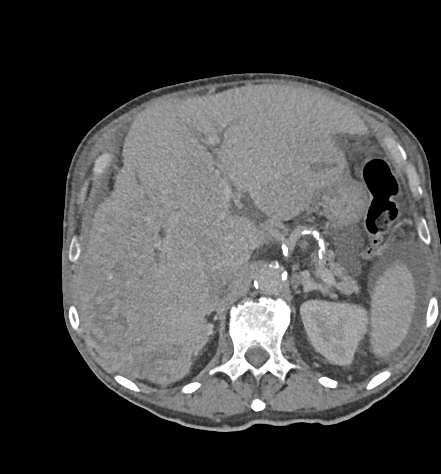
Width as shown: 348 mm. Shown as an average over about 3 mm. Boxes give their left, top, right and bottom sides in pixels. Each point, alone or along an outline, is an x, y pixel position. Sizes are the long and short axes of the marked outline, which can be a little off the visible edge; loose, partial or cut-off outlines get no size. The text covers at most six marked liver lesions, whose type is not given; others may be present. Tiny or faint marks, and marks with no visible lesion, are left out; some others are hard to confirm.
CT of the liver, transverse slice, soft-tissue window, W 400 L 40.
- Findings: This slice shows at least four marked areas, which belong to at least three liver lesions. (1a) Heterogeneous part, in the right lobe, posteriorly, at (109, 325). (1b) Hypoattenuating part in the right liver lobe, toward the back, at (146, 357). (2) Hypoattenuating lesion, in the liver, at (219, 281). (3) Hypoattenuating focal lesion, in the left hepatic lobe, at (319, 166).
- Appearance: Part 1a may consist of adjoining lesions.
- Impression: Multiple liver lesions in both lobes.